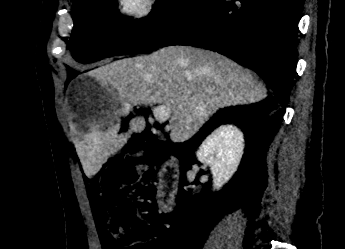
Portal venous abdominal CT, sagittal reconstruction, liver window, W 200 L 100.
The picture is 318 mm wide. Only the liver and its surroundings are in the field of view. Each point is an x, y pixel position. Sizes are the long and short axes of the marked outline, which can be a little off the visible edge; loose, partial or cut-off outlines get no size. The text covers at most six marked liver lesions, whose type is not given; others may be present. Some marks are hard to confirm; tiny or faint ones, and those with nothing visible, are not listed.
A poorly enhancing, hypoattenuating lesion is seen in the liver; it measures about 60 x 54 mm on this plane. It measures about 45 HU against about 105 HU in the liver around it.